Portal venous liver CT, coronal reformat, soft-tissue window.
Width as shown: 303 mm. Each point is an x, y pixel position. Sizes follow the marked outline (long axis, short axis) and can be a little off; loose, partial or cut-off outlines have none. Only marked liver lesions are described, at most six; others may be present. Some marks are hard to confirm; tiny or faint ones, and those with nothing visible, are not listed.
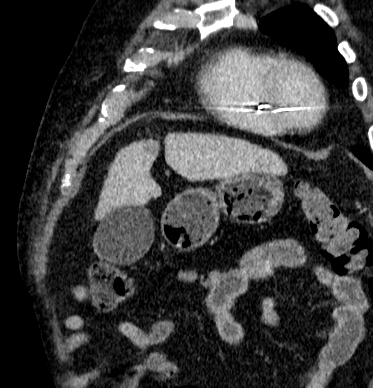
Description: Hypoattenuating focal lesion in the liver, subcapsular, about 1.1 x 1.0 cm. Its attenuation is about 75 HU; the adjacent liver is about 115 HU. Position: (150, 148).
Summary: Hypoattenuating focal lesion in the liver, up to 1.1 cm here.